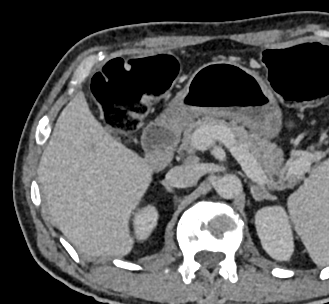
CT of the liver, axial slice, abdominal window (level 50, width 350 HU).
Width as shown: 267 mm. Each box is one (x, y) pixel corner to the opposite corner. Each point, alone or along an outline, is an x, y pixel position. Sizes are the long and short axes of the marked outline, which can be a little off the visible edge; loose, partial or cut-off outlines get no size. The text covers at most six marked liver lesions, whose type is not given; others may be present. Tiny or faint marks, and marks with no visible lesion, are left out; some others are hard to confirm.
Hypoattenuating focal lesion in the right liver lobe. This slice passes near its upper end. Position: (91, 146).